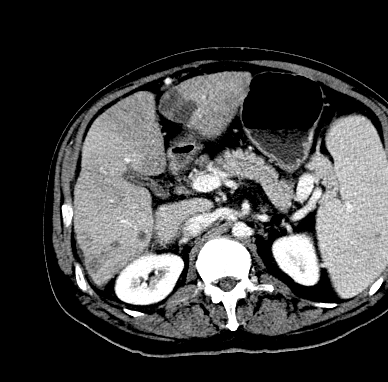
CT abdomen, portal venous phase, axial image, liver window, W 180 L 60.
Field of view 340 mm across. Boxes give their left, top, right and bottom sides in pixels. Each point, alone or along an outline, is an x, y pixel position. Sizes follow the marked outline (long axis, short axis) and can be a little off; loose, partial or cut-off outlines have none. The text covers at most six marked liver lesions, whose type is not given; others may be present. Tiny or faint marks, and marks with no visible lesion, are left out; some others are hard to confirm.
- Findings: This slice shows four marked areas, which belong to two liver lesions. (1a) Round hypoattenuating part, mainly in the left lobe, at (179, 108). This slice passes near its lower end. (2) Hypoattenuating lesion, 9 mm, in the right lobe, outline (140, 231) (143, 231) (146, 234) (146, 238) (144, 240) (141, 240) (138, 238) (138, 233). (1b) Hypoattenuating part in the right lobe, toward the back, at (94, 265). It is larger on the slices above. (1c) Hypoattenuating part in the right lobe, at (115, 244). It is larger on the slices above. Lesion 2 is too small to characterize.
- Appearance: Part 1a measures about 30 HU against about 75 HU in the liver around it.
- Impression: Multiple liver lesions in both lobes. All are hypoattenuating to the liver.